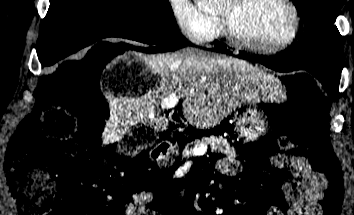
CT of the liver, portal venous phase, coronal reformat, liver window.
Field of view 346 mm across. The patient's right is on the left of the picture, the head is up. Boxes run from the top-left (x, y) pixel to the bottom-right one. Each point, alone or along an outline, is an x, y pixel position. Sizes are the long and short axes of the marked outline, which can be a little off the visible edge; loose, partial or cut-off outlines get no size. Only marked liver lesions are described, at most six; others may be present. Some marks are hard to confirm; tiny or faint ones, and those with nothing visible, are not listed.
FINDINGS: An ovoid hypoattenuating mass lesion is seen in the liver, subcapsular; it measures about 5.9 x 4.2 cm on this plane. It measures about 25 HU against about 105 HU in the liver around it. Its outline runs through 128,53 132,53 141,59 152,73 156,74 160,77 160,82 157,86 149,89 141,95 113,95 103,89 101,84 102,76 105,70 116,59 123,58.
Impression: Ovoid hypoattenuating mass lesion in the liver, up to 5.9 cm here.